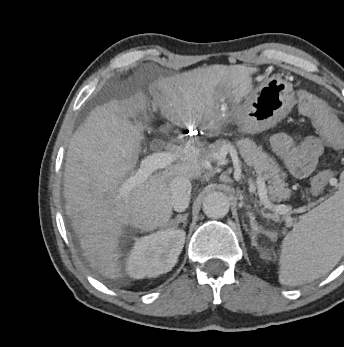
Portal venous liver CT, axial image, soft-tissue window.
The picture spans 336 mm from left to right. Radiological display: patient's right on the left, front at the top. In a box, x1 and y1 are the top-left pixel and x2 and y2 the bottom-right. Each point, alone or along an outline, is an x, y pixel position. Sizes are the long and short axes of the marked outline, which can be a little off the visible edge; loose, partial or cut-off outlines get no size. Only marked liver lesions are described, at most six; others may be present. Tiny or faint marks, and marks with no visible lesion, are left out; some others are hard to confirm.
On this image: Hypoattenuating focal lesion in the left liver lobe. It measures about 55 HU against about 80 HU in the liver around it. Position: (223, 96).
Conclusion: Hypoattenuating focal lesion in the left liver lobe on this slice.